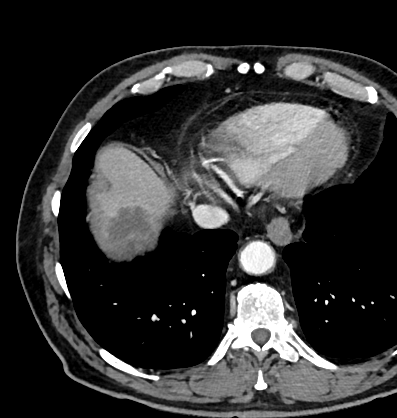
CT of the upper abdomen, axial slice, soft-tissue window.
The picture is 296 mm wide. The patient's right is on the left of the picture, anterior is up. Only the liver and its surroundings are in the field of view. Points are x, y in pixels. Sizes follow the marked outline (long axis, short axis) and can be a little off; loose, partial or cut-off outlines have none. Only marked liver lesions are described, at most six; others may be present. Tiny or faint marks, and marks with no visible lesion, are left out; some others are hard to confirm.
This slice shows a hypoattenuating lesion in the right liver lobe, abutting the liver capsule. It is hypoattenuating to the liver parenchyma by about 65 HU (30 versus 95 HU). Location on the image: (131, 231).